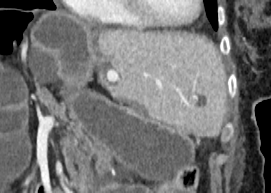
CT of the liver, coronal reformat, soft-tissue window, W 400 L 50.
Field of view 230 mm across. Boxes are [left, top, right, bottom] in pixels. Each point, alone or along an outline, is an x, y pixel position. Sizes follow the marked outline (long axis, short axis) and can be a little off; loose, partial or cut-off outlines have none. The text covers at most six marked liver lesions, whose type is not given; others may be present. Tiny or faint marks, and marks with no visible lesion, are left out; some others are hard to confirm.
FINDINGS: This plane shows a hypoattenuating lesion in the liver, about 11 x 8 mm. It measures about 15 HU against about 115 HU in the liver around it. It is well circumscribed. Outline: 198,96 204,96 206,99 206,103 202,107 198,107 196,105.
Summary: Hypoattenuating lesion, 1.1 cm, in the liver.